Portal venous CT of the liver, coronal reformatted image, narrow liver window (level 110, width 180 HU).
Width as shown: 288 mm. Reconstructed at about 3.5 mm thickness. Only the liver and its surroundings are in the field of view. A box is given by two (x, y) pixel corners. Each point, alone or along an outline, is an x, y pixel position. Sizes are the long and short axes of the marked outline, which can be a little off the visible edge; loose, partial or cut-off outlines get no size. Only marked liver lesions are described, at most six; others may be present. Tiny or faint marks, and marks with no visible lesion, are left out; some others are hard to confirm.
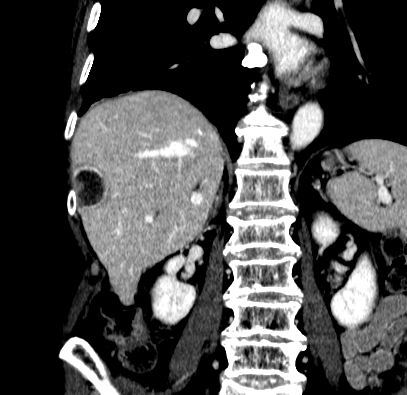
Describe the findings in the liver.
Hypoattenuating lesion in the right lobe, about 2.6 x 2.1 cm.
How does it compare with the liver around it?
Its attenuation is about 40 HU; the adjacent liver is about 130 HU. It enhances only in part, measuring from about 25 to 80 HU. It is well circumscribed.
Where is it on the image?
It lies within (75, 170)-(103, 204).